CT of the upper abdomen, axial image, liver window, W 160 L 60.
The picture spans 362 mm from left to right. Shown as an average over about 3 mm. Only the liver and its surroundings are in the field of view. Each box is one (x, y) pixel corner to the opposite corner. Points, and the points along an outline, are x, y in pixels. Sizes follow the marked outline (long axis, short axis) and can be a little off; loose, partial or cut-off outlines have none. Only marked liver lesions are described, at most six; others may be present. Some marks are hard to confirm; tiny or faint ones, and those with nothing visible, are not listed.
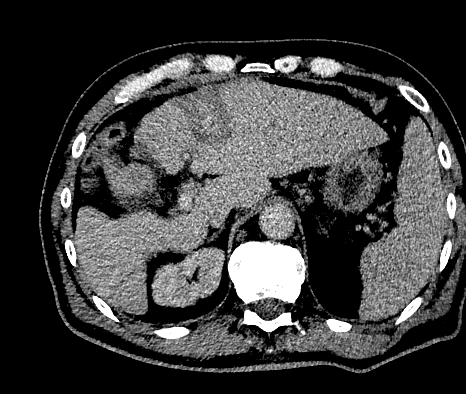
On this image: This slice shows a slightly hypoattenuating lesion in the liver, about 45 by 40 mm. It measures about 55 HU against about 70 HU in the liver around it. Outline: 211,88 219,88 221,91 221,98 229,118 231,134 228,138 221,141 211,143 199,142 196,141 191,134 189,119 184,109 184,103 190,97.
Conclusion: Slightly hypoattenuating lesion in the liver, up to 4.5 cm here.